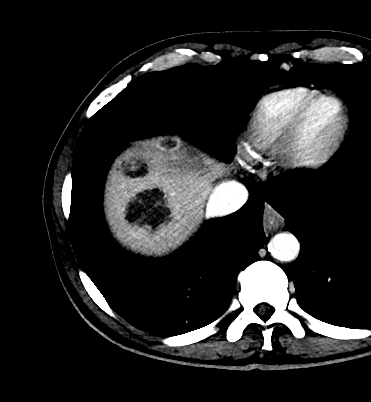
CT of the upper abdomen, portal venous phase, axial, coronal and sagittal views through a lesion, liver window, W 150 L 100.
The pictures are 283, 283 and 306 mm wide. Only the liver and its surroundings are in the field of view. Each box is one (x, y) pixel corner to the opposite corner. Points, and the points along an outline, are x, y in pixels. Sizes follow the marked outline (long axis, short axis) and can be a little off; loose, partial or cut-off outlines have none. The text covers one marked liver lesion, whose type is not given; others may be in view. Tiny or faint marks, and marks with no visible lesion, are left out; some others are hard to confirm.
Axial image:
A hypoattenuating mass lesion is seen in the right lobe; it measures about 3.5 x 3.2 cm on this slice. Its attenuation is about 40 HU; the adjacent liver is about 120 HU. It is well circumscribed. Its edge follows 154,188 160,190 163,193 170,210 170,220 166,224 155,230 150,230 130,223 125,216 126,208 130,200 136,194 144,190.
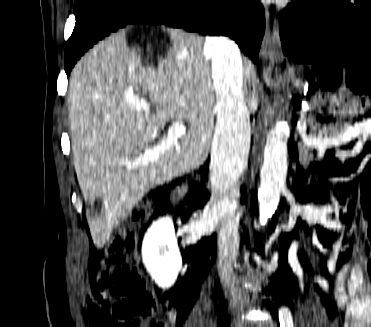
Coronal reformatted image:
3.7 x 3.2 cm. Outline: 133,24 155,24 156,28 164,28 165,32 169,32 171,39 170,50 168,54 165,55 165,58 160,59 157,66 143,66 136,51 131,50 131,47 127,46 125,32 127,28 132,28.
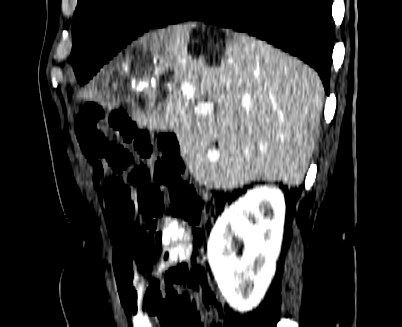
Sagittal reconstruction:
3.6 x 3.5 cm. Outline: 196,24 218,24 219,28 225,28 225,31 229,32 229,42 225,47 223,58 221,59 219,66 208,66 208,63 205,62 204,58 193,58 192,54 188,54 189,35 191,28 195,28.
Summary: The lesion is 3.6 x 3.3 x 3.3 cm in extent (transverse x anteroposterior x craniocaudal), about 18 mL.